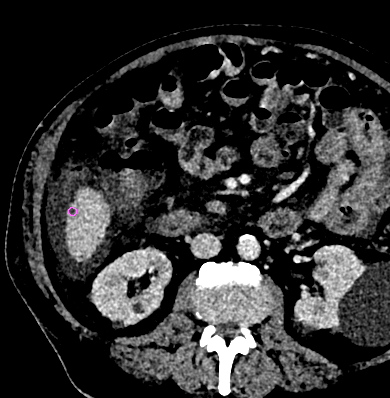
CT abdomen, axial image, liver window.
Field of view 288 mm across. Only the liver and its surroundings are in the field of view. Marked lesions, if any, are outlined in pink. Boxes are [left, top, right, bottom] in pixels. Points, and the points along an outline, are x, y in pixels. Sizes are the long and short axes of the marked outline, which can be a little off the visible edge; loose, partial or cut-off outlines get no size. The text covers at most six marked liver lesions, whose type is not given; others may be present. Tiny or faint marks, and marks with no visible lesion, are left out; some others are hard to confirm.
A hypoattenuating lesion is seen in the right hepatic lobe; it measures about 5 mm on this slice. At this size it is too small to characterize.